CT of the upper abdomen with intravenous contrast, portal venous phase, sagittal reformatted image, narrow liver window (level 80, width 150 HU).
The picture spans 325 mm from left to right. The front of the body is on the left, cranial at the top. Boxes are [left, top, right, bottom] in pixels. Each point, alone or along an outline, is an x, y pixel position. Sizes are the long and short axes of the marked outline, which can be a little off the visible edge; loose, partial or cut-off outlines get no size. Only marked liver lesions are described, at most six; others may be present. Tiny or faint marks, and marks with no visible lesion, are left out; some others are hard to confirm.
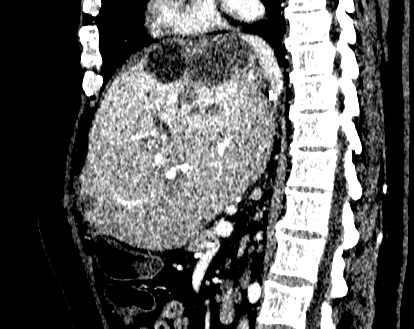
FINDINGS: There are at least four marked areas on this plane; they are parts of at least two liver lesions. (1a) Large hypoattenuating part mainly in the left lobe, at (207, 62). This plane passes near its edge. (2) 1.5 x 1.4 cm rounded poorly enhancing, hypoattenuating focal lesion in the left liver lobe, outline 84,194 89,194 95,197 96,205 93,209 83,210 80,207 79,199. (1b) Hypoattenuating part in the left lobe, at (212, 109). This plane passes near its edge. (1c) Hypoattenuating part in the liver, at (262, 86). This plane passes near its edge. Part 1a is hypoattenuating to the liver parenchyma by about 65 HU (50 versus 115 HU). It enhances only in part, measuring from about 10 to 90 HU. Its outline is notched, as when neighboring lesions touch.
IMPRESSION: Multiple liver lesions. All are hypoattenuating to the liver.